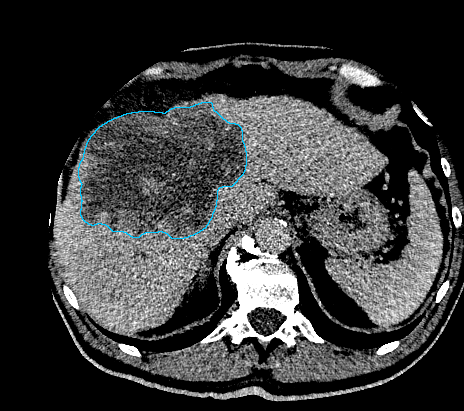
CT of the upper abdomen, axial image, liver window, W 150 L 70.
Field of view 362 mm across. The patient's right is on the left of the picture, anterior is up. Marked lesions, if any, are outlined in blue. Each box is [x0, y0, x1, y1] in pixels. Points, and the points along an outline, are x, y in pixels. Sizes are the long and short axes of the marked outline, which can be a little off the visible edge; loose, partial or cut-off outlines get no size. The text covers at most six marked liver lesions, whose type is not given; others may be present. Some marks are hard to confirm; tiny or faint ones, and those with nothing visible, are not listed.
Hypoattenuating lesion in the liver, about 142 by 107 mm. It is hypoattenuating to the liver parenchyma by about 45 HU (35 versus 80 HU).